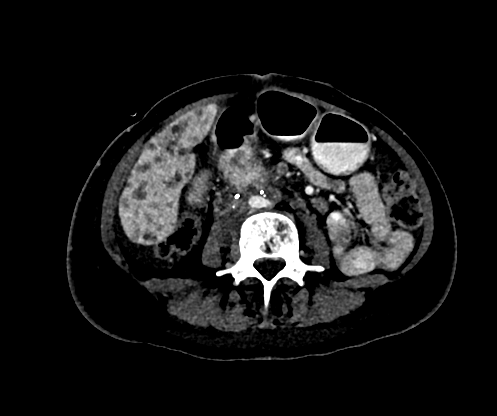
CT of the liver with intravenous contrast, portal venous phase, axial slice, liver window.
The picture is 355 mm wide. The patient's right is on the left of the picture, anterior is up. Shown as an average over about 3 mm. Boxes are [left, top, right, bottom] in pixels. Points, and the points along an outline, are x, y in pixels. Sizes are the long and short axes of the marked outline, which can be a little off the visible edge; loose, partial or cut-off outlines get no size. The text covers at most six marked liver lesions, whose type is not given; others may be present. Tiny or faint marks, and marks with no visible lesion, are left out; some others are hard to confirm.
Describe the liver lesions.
Two marked liver lesions are seen on this slice. (1) Large lesion, mostly in the right hepatic lobe, at (169, 153). This slice passes near its lower end. (2) 9 by 6 mm hypoattenuating lesion in the right lobe, within [142, 232, 153, 240]. At this size, lesion 2 is too small to characterize.